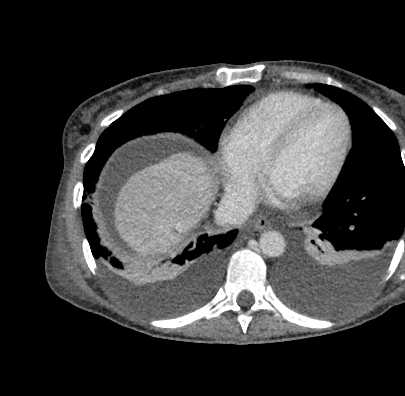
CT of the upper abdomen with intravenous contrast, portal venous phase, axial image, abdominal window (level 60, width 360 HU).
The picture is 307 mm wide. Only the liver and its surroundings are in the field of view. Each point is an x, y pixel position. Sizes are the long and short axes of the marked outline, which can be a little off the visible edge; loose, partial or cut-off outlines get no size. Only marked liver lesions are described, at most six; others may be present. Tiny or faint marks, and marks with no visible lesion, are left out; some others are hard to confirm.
This slice shows a hypoattenuating lesion in the right lobe. This slice passes near its upper end. Location on the image: (174, 231).